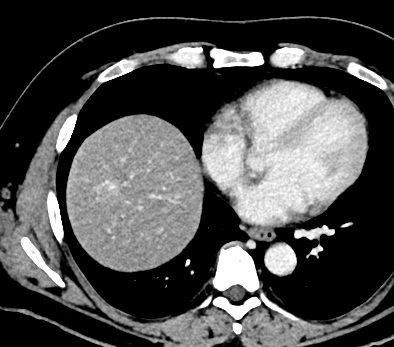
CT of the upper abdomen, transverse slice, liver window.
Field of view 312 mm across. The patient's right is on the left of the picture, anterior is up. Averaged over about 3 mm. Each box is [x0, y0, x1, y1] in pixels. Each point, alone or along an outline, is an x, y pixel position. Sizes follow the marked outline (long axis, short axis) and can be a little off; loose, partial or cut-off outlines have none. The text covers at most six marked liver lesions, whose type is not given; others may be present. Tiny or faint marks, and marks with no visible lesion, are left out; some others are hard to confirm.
Findings: There is a hyperattenuating lesion in the right lobe. It is hyperattenuating to the liver parenchyma by about 20 HU (90 versus 70 HU). Position: (107, 192).
Conclusion: Hyperattenuating lesion in the right lobe.